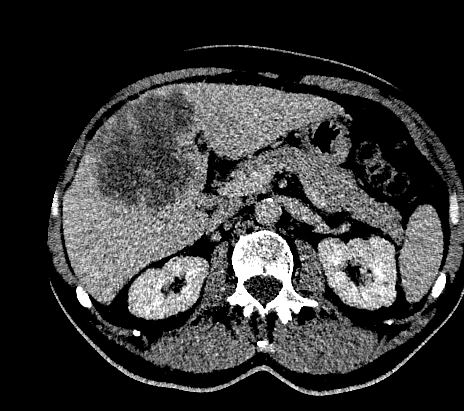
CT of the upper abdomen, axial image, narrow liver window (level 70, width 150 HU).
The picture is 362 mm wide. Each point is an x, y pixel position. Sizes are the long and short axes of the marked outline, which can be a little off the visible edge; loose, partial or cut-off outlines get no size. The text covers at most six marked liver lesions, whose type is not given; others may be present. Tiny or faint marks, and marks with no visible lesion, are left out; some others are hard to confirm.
There is a hypoattenuating lesion mainly in the right lobe, measuring about 10.1 x 8.0 cm. It measures about 40 HU against about 75 HU in the liver around it.